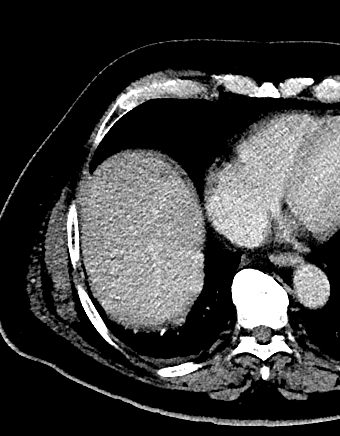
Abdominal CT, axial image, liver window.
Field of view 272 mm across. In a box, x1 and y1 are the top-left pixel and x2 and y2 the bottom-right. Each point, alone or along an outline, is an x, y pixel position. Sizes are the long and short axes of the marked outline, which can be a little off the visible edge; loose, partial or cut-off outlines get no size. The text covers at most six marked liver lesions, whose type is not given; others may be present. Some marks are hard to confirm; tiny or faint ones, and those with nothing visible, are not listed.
This slice shows a faintly hypoattenuating lesion in the right lobe. It is larger on the slices below. Its attenuation is about 40 HU; the adjacent liver is about 55 HU. Position: (164, 172).